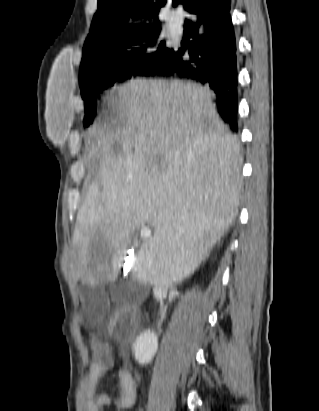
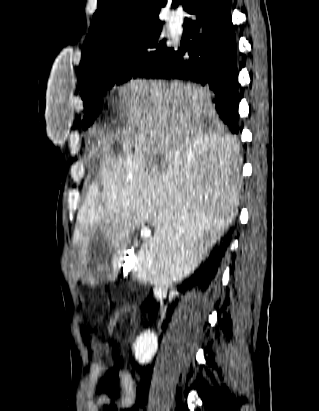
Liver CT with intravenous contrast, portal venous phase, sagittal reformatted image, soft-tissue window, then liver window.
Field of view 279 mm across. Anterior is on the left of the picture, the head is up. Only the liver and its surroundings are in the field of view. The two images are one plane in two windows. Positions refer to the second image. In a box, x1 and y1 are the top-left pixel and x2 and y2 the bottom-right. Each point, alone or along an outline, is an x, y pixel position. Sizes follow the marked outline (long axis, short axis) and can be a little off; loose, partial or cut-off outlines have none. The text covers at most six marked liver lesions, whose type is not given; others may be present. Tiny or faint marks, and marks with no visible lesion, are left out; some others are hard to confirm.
This plane shows at least seven marked areas, which belong to at least four liver lesions. (1a) Hypoattenuating, poorly enhancing part, 42 x 28 mm, in the liver, within x1=85 y1=226 x2=119 y2=273. (1b) Poorly enhancing, hypoattenuating part in the liver, at (115, 118). (2) Hypoattenuating focal lesion, in the liver, at (157, 160). (1c) Poorly enhancing, hypoattenuating part in the liver, at (96, 162). (3) Hypoattenuating lesion in the liver, at (207, 124). (1d) 13 x 11 mm poorly enhancing, hypoattenuating part in the liver, within x1=110 y1=141 x2=122 y2=153. Part 1a's attenuation is about 55 HU; the adjacent liver is about 85 HU.